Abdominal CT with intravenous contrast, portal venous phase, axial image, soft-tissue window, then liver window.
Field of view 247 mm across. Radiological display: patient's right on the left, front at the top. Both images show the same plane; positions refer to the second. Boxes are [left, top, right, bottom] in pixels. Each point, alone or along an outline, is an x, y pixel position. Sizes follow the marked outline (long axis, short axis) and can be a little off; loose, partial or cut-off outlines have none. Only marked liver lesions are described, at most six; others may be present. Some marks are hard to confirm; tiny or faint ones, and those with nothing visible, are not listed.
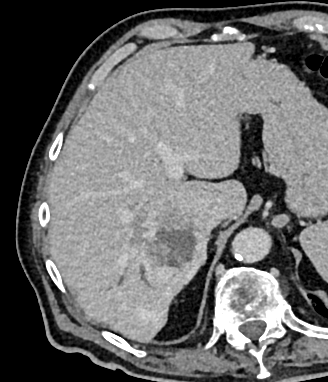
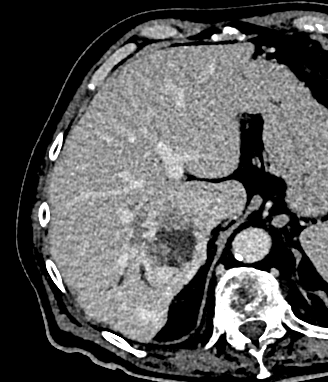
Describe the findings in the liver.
This slice shows two marked liver lesions. (1) Hypoattenuating mass, mainly in the right lobe, at (174, 245). (2) Hypoattenuating lesion in the right liver lobe, at (140, 219).
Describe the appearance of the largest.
Lesion 1 measures about 60 HU against about 110 HU in the liver around it. It is partially enhancing, ranging from about 20 to 100 HU.